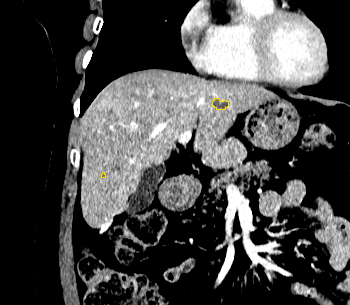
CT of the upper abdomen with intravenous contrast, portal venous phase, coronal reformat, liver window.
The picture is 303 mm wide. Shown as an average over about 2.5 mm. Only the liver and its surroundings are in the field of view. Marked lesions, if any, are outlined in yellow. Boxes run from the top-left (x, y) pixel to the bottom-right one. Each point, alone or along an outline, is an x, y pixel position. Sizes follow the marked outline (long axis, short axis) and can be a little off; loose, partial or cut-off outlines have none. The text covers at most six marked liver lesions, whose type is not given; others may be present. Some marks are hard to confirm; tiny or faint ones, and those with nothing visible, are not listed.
Two marked liver lesions are seen on this plane. (1) Hypoattenuating, poorly enhancing lesion, 13 by 8 mm, in the left hepatic lobe, at (220, 105). (2) 3 mm hypoattenuating lesion in the right liver lobe, at (103, 175). At this size, lesion 2 is too small to characterize. Lesion 1 measures about 45 HU against about 90 HU in the liver around it.